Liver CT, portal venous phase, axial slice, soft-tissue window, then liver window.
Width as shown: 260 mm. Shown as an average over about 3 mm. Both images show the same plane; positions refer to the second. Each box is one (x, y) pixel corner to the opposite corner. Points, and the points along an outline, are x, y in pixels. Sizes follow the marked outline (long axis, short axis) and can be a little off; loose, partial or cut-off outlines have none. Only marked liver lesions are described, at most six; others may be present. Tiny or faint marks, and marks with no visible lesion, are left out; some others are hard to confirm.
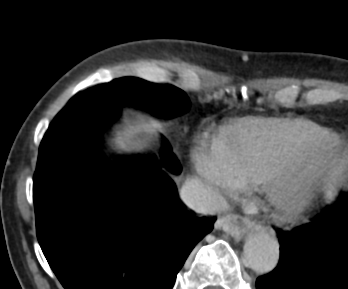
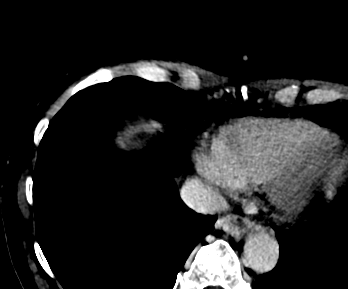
There is a hypoattenuating focal lesion in the liver, abutting the liver capsule. This slice passes near its upper end. Its attenuation is about 10 HU; the adjacent liver is about 85 HU. It lies at (141, 138).